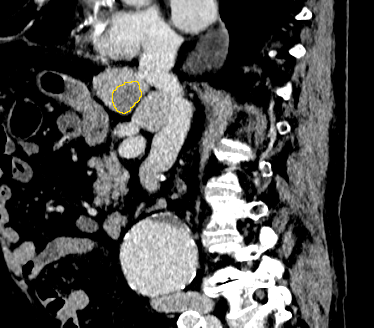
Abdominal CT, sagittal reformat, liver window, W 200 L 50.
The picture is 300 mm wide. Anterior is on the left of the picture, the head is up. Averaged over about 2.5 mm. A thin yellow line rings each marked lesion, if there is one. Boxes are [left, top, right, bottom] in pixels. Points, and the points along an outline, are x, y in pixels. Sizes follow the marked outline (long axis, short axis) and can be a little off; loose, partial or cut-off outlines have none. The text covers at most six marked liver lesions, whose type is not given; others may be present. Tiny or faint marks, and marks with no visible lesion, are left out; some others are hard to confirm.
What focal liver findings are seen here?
There is a hypoattenuating lesion in the liver, measuring about 27 by 19 mm.
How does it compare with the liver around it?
It measures about 50 HU against about 80 HU in the liver around it.